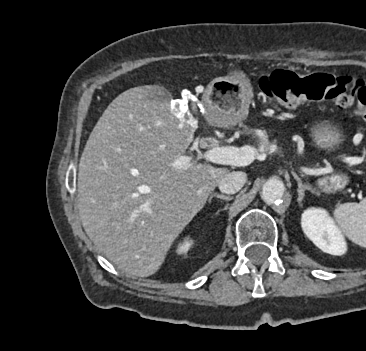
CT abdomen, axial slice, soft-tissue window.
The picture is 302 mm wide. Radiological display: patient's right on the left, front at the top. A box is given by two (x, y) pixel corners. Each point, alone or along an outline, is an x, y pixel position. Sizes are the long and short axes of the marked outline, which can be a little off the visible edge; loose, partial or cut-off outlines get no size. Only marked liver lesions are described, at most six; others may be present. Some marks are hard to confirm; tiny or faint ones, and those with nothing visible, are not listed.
Hypoattenuating focal lesion in the liver, abutting the liver capsule, about 20 by 11 mm. Its attenuation is about 30 HU; the adjacent liver is about 70 HU. Location on the image: (146, 88)-(169, 100).